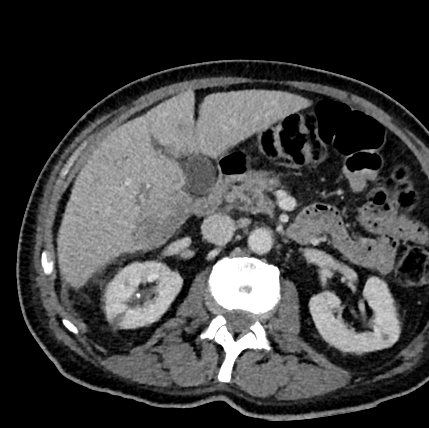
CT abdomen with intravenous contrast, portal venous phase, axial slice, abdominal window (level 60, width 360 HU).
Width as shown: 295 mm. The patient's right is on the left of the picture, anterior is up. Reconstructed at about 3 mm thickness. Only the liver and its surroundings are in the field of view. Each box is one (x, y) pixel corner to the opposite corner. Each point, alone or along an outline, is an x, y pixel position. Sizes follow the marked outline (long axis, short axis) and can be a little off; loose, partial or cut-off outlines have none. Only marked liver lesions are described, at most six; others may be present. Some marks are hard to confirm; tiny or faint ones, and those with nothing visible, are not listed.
Hypoattenuating mass lesion mostly in the right hepatic lobe, subcapsular, about 4.7 x 2.6 cm. It is hypoattenuating to the liver parenchyma by about 35 HU (60 versus 95 HU). Outline: 175,195 184,196 190,203 190,210 182,223 173,233 153,246 144,246 136,243 134,241 133,232 142,210 148,205 158,205.